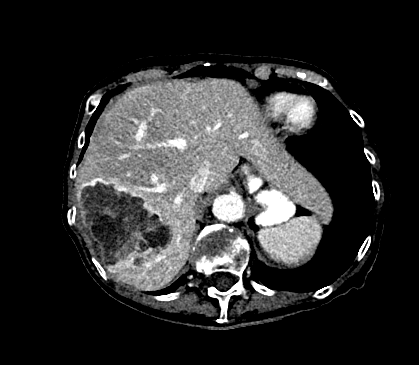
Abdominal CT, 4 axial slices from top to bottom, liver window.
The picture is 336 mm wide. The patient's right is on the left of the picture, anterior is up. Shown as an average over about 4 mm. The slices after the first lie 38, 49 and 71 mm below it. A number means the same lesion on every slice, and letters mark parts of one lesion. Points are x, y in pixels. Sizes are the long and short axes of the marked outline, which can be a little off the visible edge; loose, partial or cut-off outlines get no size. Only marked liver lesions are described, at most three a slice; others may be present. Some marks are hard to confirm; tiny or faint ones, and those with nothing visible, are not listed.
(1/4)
(1) There is a hypoattenuating lesion in the right lobe, measuring about 81 by 59 mm. It is hypoattenuating to the liver parenchyma by about 80 HU (55 versus 135 HU). Its attenuation is heterogeneous, from about 25 to 105 HU.
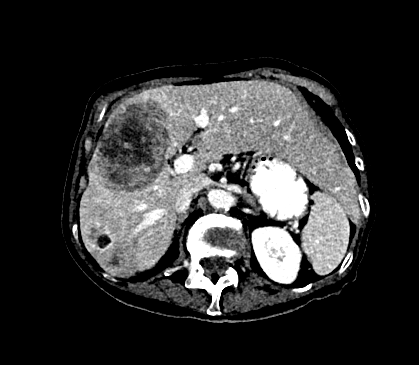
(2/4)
There are three marked areas on this slice; they are parts of two liver lesions. (2) 79 by 56 mm ovoid hypoattenuating mass mostly in the right hepatic lobe, at (132, 149). (1a) Hypoattenuating part in the right hepatic lobe, toward the back, at (119, 258). This slice passes near its lower end. (1b) Oval hypoattenuating part in the right liver lobe, posteriorly, at (98, 236). This slice passes near its lower end. Lesion 2 measures about 75 HU against about 140 HU in the liver around it. It is heterogeneous, ranging from about 30 to 110 HU.
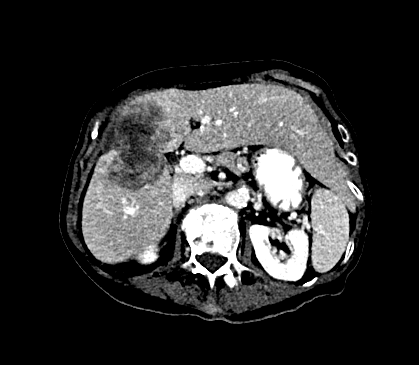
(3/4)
(2) Hypoattenuating mass lesion mainly in the right lobe, about 74 by 54 mm. It is hypoattenuating to the liver parenchyma by about 60 HU (75 versus 135 HU). It is heterogeneous, ranging from about 35 to 115 HU.
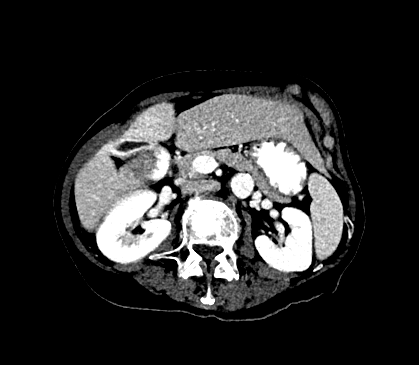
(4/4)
(2) Hypoattenuating lesion in the right liver lobe. This slice passes near its lower end. It measures about 110 HU against about 135 HU in the liver around it. Position: (142, 165).
Conclusion: Marked liver lesions in the right lobe; areas that are separate on one slice join above or below it.